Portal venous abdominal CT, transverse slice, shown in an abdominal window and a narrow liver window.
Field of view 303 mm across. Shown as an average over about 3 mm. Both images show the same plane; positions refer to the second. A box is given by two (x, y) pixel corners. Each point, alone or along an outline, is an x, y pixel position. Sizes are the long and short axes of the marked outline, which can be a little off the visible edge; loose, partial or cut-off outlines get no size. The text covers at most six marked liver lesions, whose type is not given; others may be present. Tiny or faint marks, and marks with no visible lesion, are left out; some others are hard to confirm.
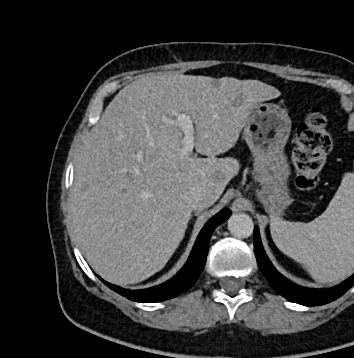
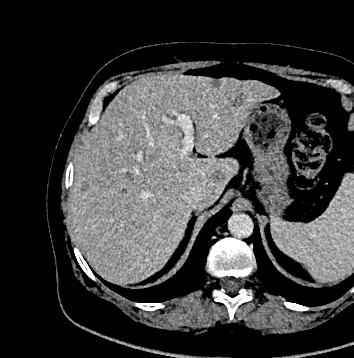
Description: This slice shows at least four marked liver lesions. (1) 1.4 x 1.2 cm round hypoattenuating focal lesion in the left lobe, within (229, 91)-(244, 106). (2) 1.2 x 1.0 cm hypoattenuating lesion in the liver, within (211, 171)-(224, 181). (3) Hypoattenuating lesion, 0.8 cm, in the left hepatic lobe, abutting the liver capsule, within (212, 80)-(220, 87). (4) Hypoattenuating lesion, 0.8 cm, in the right liver lobe, within (81, 183)-(88, 190). Lesions 3 and 4 are too small to characterize. Lesion 1 is hypoattenuating to the liver parenchyma by about 20 HU (55 versus 75 HU).
Impression: Multiple liver lesions in both lobes, up to 1.4 cm here. All are hypoattenuating to the liver.